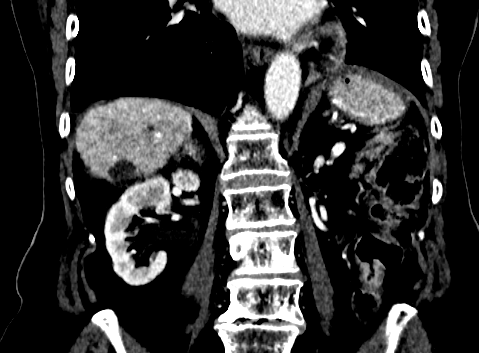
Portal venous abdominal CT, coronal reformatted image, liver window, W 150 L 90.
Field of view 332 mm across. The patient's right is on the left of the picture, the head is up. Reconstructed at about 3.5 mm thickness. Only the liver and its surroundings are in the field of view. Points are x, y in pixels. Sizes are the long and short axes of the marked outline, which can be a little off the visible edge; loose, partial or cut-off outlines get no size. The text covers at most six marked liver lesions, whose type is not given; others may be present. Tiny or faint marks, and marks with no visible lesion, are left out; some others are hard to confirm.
On this image: A hypoattenuating lesion is seen in the right hepatic lobe; it measures about 19 x 14 mm on this plane. It measures about 30 HU against about 105 HU in the liver around it.
Conclusion: Hypoattenuating lesion, 1.9 cm, in the right hepatic lobe.